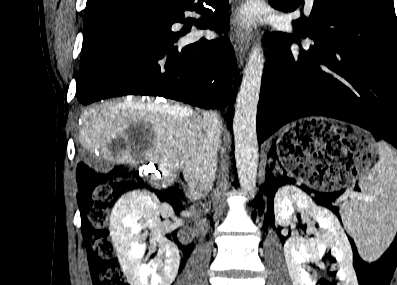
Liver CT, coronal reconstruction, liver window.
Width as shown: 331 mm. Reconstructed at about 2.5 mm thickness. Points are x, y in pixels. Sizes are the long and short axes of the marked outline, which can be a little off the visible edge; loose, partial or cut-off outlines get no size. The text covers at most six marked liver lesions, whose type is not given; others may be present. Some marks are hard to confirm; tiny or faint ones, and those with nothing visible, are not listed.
FINDINGS: Hypoattenuating mass in the right liver lobe, about 4.1 x 2.8 cm. It measures about 50 HU against about 95 HU in the liver around it.
Summary: Hypoattenuating mass, 4.1 cm, in the right liver lobe.